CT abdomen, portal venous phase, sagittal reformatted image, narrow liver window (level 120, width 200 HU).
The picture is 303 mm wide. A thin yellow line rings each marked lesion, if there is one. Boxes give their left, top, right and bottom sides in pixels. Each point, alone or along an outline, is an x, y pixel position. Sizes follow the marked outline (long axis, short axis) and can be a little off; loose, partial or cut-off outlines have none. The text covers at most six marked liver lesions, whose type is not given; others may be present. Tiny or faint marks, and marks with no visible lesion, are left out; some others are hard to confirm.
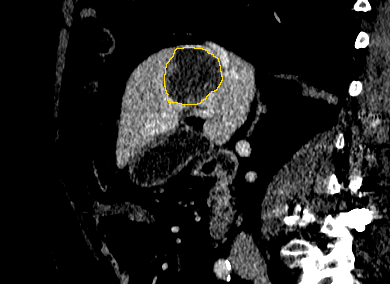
{"findings": "Poorly enhancing, hypoattenuating lesion in the liver, about 5.0 x 4.3 cm.", "appearance": "Its attenuation is about 45 HU; the adjacent liver is about 130 HU. It is well circumscribed.", "impression": "Poorly enhancing, hypoattenuating lesion in the liver, 5.0 cm on this plane."}